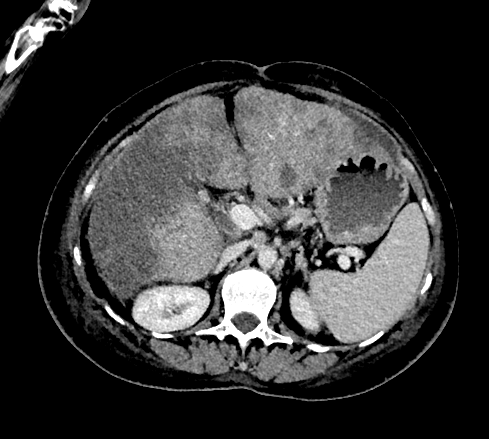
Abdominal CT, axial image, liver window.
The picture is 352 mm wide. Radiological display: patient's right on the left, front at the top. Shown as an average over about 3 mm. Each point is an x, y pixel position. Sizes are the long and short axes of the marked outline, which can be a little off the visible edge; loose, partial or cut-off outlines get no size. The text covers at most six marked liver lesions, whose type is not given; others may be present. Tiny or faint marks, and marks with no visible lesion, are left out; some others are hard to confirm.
Description: At least five marked liver lesions are seen on this slice. (1) 122 by 56 mm hypoattenuating mass mainly in the right lobe, subcapsular, at (144, 183). (2) Hypoattenuating lesion, in the left hepatic lobe, at (364, 138). (3) 17 by 12 mm oval hypoattenuating focal lesion in the left liver lobe, at (288, 177). (4) Faintly hypoattenuating lesion, in the left lobe, at (323, 127). (5) Hypoattenuating focal lesion, in the left hepatic lobe, at (388, 147). Lesion 1 is hypoattenuating to the liver parenchyma by about 30 HU (25 versus 55 HU).
Conclusion: Multiple liver lesions in both lobes, up to 12.2 cm here. All are hypoattenuating to the liver.